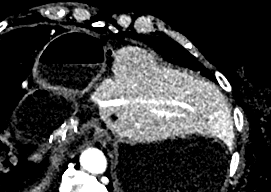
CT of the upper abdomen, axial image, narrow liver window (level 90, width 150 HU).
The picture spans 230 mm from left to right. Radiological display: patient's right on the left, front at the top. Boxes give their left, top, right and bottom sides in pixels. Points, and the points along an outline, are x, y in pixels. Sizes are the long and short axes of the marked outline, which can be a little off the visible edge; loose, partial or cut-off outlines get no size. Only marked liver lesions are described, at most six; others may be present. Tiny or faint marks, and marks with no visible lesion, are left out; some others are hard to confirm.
A hypoattenuating lesion is seen in the liver; it measures about 0.7 cm on this slice. At this size it is too small to characterize. Outline: (112, 114) (114, 114) (117, 118) (114, 121) (110, 119) (110, 116).